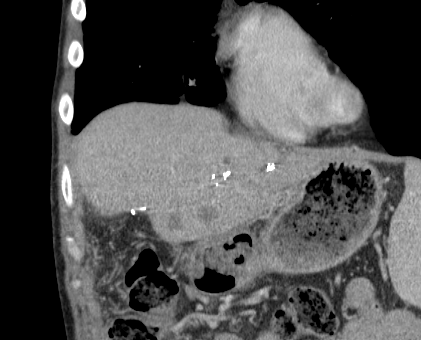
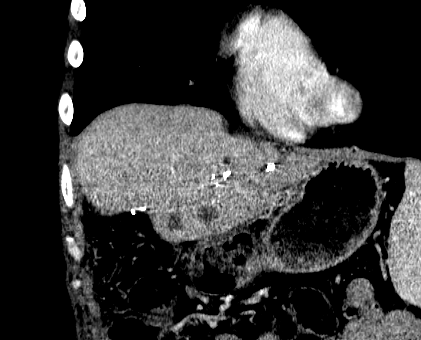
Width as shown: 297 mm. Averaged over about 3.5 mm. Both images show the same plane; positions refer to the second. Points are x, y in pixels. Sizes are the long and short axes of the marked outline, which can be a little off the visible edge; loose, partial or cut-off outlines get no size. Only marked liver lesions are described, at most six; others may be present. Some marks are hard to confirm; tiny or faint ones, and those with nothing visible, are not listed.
CT of the upper abdomen, portal venous phase, coronal reconstruction, soft-tissue window, then liver window.
On this image: This plane shows two marked liver lesions. (1) Hypoattenuating, poorly enhancing lesion, 14 by 13 mm, in the liver, at (206, 214). (2) Poorly enhancing, hypoattenuating lesion, 12 by 10 mm, in the liver, at (174, 223). Lesion 1 measures about 45 HU against about 85 HU in the liver around it.
Impression: Multiple liver lesions, up to 1.4 cm here.